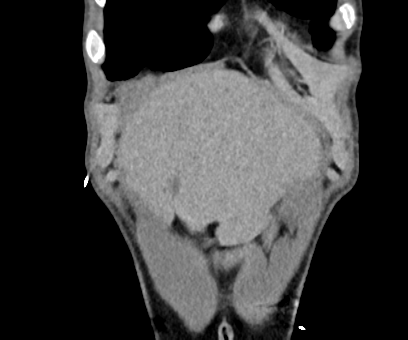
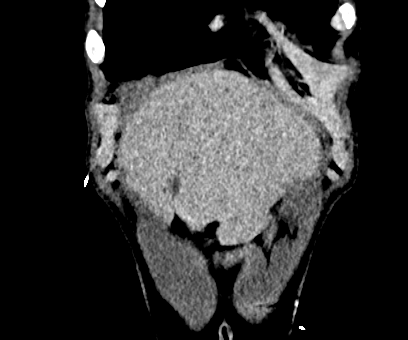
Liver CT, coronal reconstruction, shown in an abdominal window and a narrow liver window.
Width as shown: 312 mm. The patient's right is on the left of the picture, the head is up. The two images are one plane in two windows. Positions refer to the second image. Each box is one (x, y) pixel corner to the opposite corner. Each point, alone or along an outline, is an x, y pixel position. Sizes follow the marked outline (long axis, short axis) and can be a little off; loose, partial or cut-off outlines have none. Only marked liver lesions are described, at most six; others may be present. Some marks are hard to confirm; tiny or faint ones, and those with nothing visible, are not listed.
Findings: This plane shows a hypoattenuating lesion in the liver. Its attenuation is about 60 HU; the adjacent liver is about 95 HU. Location on the image: (173, 187).
Conclusion: Hypoattenuating lesion in the liver on this plane.